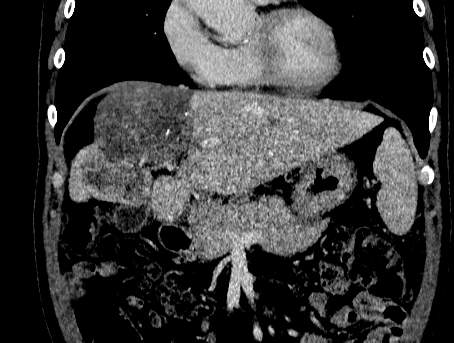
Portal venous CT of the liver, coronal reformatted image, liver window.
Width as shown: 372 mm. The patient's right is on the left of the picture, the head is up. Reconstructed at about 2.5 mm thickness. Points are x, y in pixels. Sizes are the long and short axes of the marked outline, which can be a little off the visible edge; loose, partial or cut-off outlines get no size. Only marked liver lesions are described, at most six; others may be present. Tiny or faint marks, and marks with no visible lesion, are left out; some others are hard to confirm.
- Findings: Two focal liver lesions are marked on this plane. (1) Lobulated hypoattenuating, poorly enhancing lesion mostly in the right hepatic lobe, abutting the liver capsule, 112 by 78 mm overall, at (151, 122). (2) Oval poorly enhancing, hypoattenuating lesion, in the left liver lobe, at (273, 122). Only its margin lies in this plane.
- Appearance: Lesion 1 measures about 55 HU against about 95 HU in the liver around it. It may consist of adjoining lesions.
- Impression: Two liver lesions in both lobes, the largest 11.2 cm on this plane.